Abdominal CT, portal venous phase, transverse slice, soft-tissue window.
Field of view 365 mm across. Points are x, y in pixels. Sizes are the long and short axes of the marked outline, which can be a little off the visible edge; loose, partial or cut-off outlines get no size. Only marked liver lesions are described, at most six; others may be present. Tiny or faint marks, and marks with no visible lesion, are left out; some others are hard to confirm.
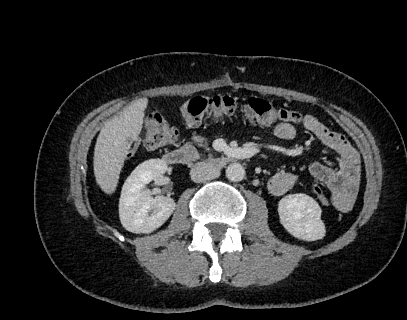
Description: A hypoattenuating focal lesion is seen in the right lobe; it measures about 6 mm on this slice. At this size it is too small to characterize. Location on the image: (128, 139).
Impression: Hypoattenuating focal lesion in the right lobe, 6 mm on this slice.